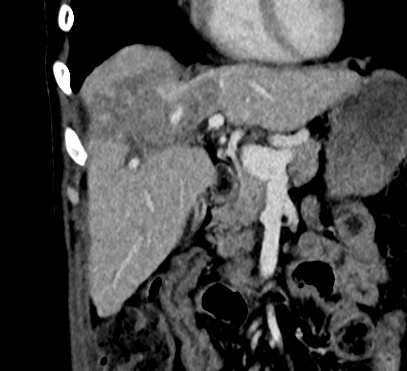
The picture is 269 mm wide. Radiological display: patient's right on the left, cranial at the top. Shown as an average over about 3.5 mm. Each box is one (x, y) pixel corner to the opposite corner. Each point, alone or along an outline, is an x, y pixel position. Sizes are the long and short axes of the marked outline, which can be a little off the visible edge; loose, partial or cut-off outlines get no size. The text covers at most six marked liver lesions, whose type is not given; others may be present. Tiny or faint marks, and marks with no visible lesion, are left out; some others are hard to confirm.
Abdominal CT with intravenous contrast, portal venous phase, coronal reformatted image, liver window.
FINDINGS: Lobulated hypoattenuating lesion in the liver, about 90 x 54 mm overall. It measures about 80 HU against about 100 HU in the liver around it. It may consist of adjoining lesions. Location on the image: (90, 68) to (218, 152).
Impression: Lobulated hypoattenuating lesion, 9.0 cm, in the liver.